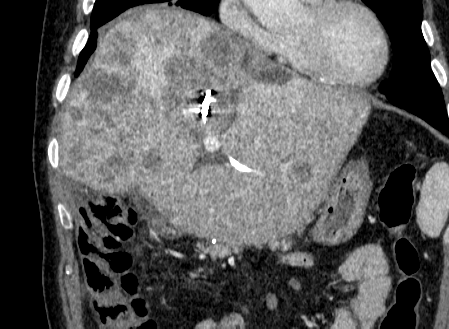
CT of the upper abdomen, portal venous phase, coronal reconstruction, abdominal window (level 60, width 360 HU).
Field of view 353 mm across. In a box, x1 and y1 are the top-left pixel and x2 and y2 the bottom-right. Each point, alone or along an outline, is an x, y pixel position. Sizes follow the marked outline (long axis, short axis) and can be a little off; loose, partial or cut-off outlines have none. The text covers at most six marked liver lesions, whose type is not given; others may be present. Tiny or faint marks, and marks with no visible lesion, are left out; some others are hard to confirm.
This plane shows at least four marked areas, which belong to at least two liver lesions. (1a) Large heterogeneous part in the liver, at (207, 83). (1b) Large hypoattenuating part, in the right hepatic lobe, at (102, 88). (1c) Round poorly enhancing, hypoattenuating part, 18 by 17 mm, in the liver, within x1=142 y1=150 x2=162 y2=171. (2) Poorly enhancing, hypoattenuating focal lesion, 17 by 14 mm, in the left lobe, within x1=293 y1=162 x2=311 y2=181. Part 1a is heterogeneous, ranging from about 15 to 150 HU. It could be a cluster of lesions or two adjacent lesions that have merged. A markedly hyperattenuating focus of over 1000 HU lies within it at (205, 105).